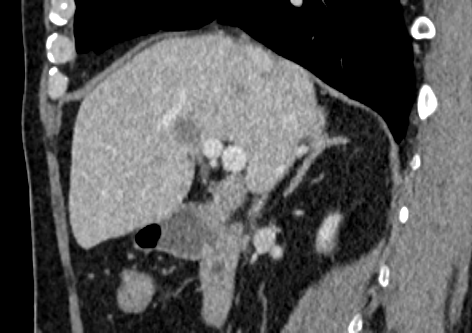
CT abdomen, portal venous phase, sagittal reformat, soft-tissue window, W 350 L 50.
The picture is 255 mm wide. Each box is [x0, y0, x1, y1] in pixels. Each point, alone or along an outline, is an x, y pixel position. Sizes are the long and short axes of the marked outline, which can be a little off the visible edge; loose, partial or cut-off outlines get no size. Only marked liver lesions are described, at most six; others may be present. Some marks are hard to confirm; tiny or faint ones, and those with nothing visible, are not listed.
Description: Three marked liver lesions are seen on this plane. (1) Ovoid hypoattenuating, poorly enhancing lesion, 1.8 x 1.4 cm, in the liver, within [173, 116, 199, 147]. (2) Hypoattenuating lesion, in the liver, at (237, 88). This plane passes near its edge. (3) Hypoattenuating lesion, in the liver, at (157, 160). This plane passes near its edge. Lesion 1's attenuation is about 50 HU; the adjacent liver is about 105 HU.
Impression: Three liver lesions, the largest 1.8 cm on this plane. All are hypoattenuating to the liver.